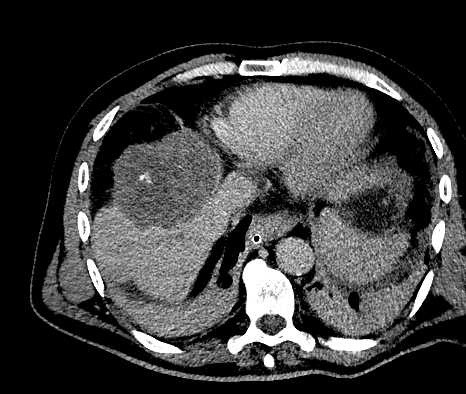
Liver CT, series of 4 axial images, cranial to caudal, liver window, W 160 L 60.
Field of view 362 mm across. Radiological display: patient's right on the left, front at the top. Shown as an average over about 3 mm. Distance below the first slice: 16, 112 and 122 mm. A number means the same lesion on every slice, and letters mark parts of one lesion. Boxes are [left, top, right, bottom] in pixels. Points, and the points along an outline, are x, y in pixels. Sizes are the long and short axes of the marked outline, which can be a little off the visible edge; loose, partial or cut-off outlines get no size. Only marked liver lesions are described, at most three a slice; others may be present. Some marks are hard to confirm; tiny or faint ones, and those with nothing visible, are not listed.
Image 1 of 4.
(1) Hypoattenuating lesion mainly in the right lobe, about 87 by 68 mm. It measures about 40 HU against about 70 HU in the liver around it. Location on the image: [113, 132, 218, 228].
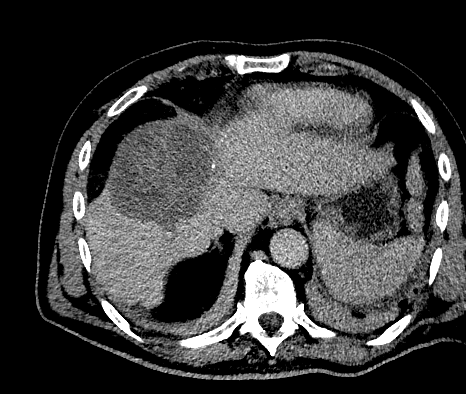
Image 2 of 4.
(1) A rounded hypoattenuating lesion is seen mainly in the right lobe; it measures about 94 by 80 mm on this slice. Its attenuation is about 40 HU; the adjacent liver is about 70 HU. Position: [107, 121, 219, 227].
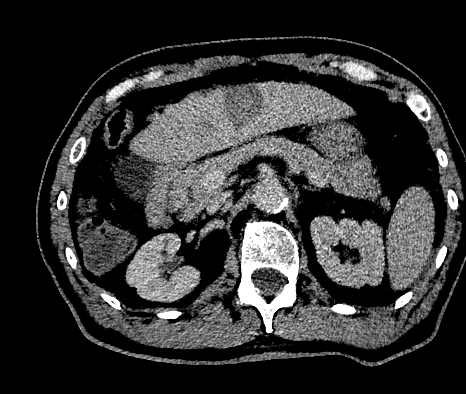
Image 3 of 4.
One marked liver lesion appears as two separate parts on this slice. (1a) Round hypoattenuating part, mostly in the left hepatic lobe, subcapsular, at (242, 102). This slice passes near its lower end. (1b) Hypoattenuating part in the liver, at (206, 126). It is larger on the slices above. Part 1a is hypoattenuating to the liver parenchyma by about 25 HU (50 versus 75 HU).
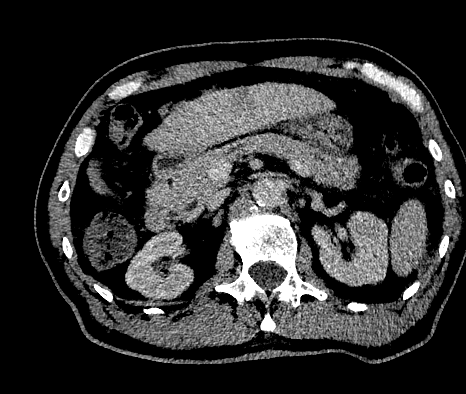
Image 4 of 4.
(1) There is a faintly hypoattenuating lesion in the left hepatic lobe. This slice passes near its lower end. It measures about 55 HU against about 70 HU in the liver around it. Position: (241, 98).
Impression: Marked liver lesions in both lobes; areas that are separate on one slice join above or below it.